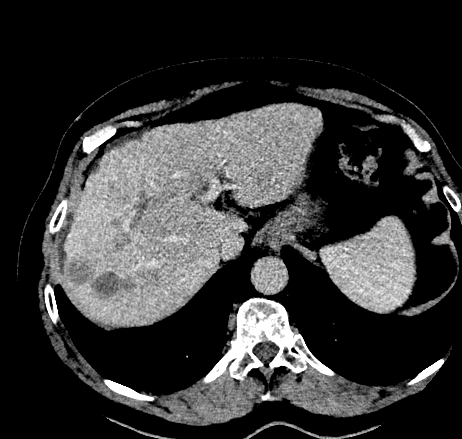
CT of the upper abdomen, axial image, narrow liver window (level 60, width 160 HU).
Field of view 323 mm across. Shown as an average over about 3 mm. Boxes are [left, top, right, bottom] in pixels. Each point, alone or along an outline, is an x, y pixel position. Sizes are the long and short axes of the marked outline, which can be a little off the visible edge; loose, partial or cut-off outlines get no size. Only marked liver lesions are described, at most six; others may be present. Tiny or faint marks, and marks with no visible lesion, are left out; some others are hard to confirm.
Findings: At least two marked liver lesions are seen on this slice. (1) Hypoattenuating mass lesion, 49 x 19 mm overall, in the right hepatic lobe, toward the back, outline 74,259 81,259 89,262 94,276 112,272 120,278 128,279 133,285 130,288 122,290 109,297 101,297 93,289 90,280 82,283 75,283 68,279 66,275 66,266 68,262. (2) Hypoattenuating lesion, in the right lobe, at (119, 244). It is larger on the slices below. Lesion 1 measures about 55 HU against about 85 HU in the liver around it. It could be a cluster of lesions or two adjacent lesions that have merged.
Impression: Multiple liver lesions in the right lobe, up to 4.9 cm here.